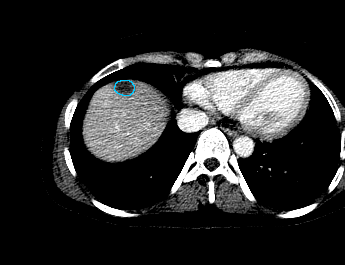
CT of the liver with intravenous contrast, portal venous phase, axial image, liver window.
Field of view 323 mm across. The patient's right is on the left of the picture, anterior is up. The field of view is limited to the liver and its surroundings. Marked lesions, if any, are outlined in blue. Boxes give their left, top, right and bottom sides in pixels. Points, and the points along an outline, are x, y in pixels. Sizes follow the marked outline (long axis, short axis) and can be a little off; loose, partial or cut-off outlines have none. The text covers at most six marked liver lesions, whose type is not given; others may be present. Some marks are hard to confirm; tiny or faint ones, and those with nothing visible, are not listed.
Hypoattenuating, poorly enhancing focal lesion in the right hepatic lobe, toward the front, subcapsular, about 1.8 x 1.3 cm. Its attenuation is about 45 HU; the adjacent liver is about 115 HU.